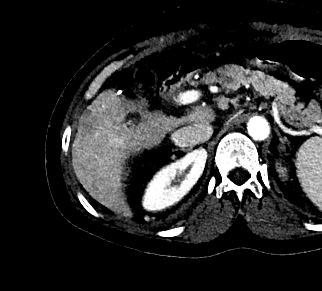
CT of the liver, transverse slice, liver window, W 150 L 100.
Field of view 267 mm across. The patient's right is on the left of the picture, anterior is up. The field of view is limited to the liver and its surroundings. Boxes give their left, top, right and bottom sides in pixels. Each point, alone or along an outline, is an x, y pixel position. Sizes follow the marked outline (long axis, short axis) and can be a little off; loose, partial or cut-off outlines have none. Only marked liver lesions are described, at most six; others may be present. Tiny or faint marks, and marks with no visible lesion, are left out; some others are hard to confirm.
FINDINGS: Hypoattenuating lesion in the right liver lobe. This slice passes near its lower end. It measures about 90 HU against about 110 HU in the liver around it. It lies at (88, 125).
IMPRESSION: Hypoattenuating lesion in the right liver lobe.